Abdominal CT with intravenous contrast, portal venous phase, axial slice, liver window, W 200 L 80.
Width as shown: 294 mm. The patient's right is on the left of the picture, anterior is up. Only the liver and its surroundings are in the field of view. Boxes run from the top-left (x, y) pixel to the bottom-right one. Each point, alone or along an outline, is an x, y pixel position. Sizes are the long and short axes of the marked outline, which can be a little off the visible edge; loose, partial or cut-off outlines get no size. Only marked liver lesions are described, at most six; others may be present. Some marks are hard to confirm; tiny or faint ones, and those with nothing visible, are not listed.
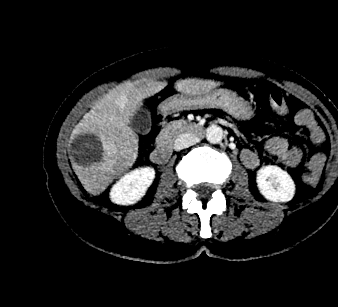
FINDINGS: Hypoattenuating mass lesion in the right lobe, about 32 x 30 mm. Its attenuation is about 35 HU; the adjacent liver is about 100 HU. It is well circumscribed. Its bounding box is (70, 133) to (103, 166).
Impression: Hypoattenuating mass lesion, 3.2 cm, in the right lobe.